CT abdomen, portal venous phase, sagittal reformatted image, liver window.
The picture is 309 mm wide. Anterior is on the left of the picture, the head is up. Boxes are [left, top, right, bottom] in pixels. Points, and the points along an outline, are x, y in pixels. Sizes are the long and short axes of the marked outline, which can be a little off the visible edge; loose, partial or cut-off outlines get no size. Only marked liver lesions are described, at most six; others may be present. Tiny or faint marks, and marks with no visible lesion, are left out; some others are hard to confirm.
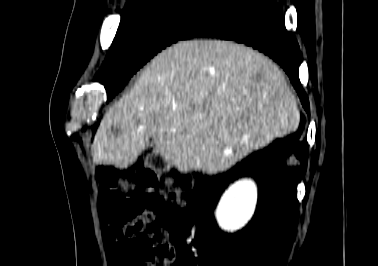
- Findings: Two focal liver lesions are marked on this plane. (1) Hypoattenuating focal lesion in the right lobe, anteriorly, at (113, 133). (2) Hypoattenuating lesion, 0.9 cm, in the right liver lobe, toward the back, within [253, 73, 262, 82].
- Appearance: Lesion 1 is hypoattenuating to the liver parenchyma by about 30 HU (85 versus 115 HU).
- Impression: Multiple liver lesions in the right lobe.